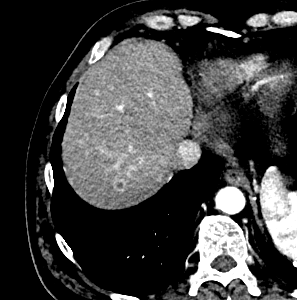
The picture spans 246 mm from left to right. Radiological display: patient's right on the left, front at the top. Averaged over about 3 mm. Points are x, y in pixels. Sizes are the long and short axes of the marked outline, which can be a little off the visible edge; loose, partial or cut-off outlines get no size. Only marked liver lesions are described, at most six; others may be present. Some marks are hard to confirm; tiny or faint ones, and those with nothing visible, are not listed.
CT abdomen, axial slice, liver window, W 200 L 60.
- Findings: A hypoattenuating focal lesion is seen in the right hepatic lobe.
- Position: It lies at (119, 185).
- Impression: Hypoattenuating focal lesion in the right hepatic lobe.